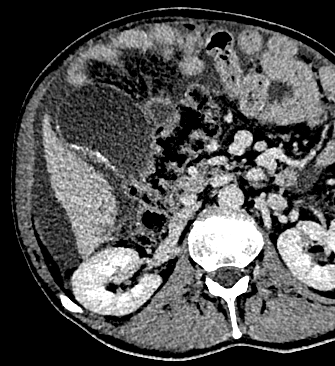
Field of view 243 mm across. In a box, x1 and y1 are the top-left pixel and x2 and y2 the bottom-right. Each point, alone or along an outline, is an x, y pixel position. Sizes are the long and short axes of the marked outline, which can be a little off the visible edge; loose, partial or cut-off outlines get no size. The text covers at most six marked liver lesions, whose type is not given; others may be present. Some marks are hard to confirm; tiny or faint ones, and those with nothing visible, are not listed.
CT of the liver, transverse slice, liver window.
This slice shows a hypoattenuating focal lesion in the right hepatic lobe. Location on the image: (106, 230).